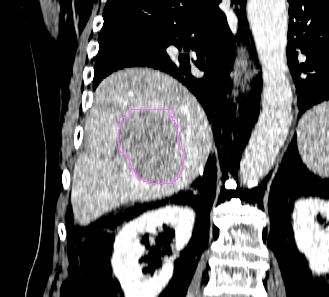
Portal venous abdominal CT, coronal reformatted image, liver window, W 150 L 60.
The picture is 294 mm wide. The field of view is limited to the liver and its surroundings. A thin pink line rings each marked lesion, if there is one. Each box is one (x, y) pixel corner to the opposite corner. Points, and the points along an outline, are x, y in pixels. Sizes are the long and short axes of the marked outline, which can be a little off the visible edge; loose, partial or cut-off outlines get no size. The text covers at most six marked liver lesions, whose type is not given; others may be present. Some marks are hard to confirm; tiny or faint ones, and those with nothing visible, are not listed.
There is a hypoattenuating lesion in the right lobe, measuring about 7.4 x 5.5 cm. It measures about 80 HU against about 100 HU in the liver around it.